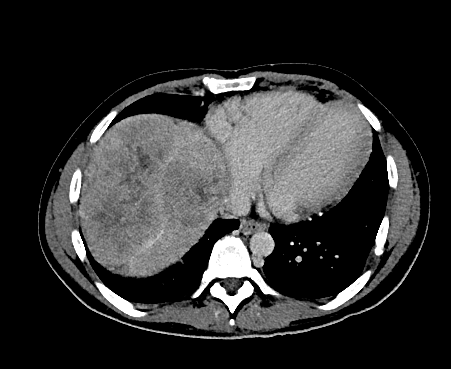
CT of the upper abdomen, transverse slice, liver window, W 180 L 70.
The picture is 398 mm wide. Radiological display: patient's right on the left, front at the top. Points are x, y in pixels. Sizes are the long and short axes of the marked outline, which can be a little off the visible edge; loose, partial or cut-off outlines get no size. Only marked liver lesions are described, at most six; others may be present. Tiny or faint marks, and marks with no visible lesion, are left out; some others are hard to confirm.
Description: Lobulated mildly hypoattenuating lesion in the liver, about 141 by 113 mm overall. Its attenuation is about 65 HU; the adjacent liver is about 80 HU. It could be a cluster of lesions or two adjacent lesions that have merged.
Impression: Lobulated mildly hypoattenuating lesion in the liver, 14.1 cm on this slice.